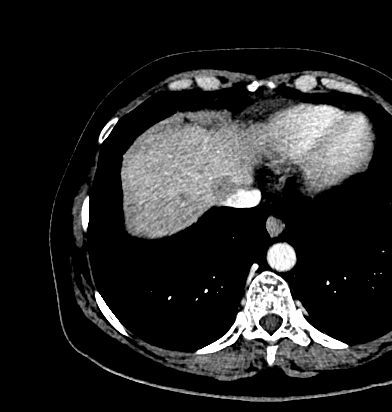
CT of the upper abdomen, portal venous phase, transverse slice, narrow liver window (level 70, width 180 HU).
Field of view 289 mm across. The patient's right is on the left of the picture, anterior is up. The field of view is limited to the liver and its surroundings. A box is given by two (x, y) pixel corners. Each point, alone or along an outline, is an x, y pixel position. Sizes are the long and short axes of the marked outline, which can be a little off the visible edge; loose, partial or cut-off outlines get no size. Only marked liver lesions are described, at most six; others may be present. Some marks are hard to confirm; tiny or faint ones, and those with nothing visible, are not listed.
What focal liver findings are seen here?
This slice shows a hypoattenuating lesion in the liver, about 1.8 x 1.7 cm.
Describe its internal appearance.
Its attenuation is about 75 HU; the adjacent liver is about 100 HU.
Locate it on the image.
Location on the image: (212, 177)-(235, 199).